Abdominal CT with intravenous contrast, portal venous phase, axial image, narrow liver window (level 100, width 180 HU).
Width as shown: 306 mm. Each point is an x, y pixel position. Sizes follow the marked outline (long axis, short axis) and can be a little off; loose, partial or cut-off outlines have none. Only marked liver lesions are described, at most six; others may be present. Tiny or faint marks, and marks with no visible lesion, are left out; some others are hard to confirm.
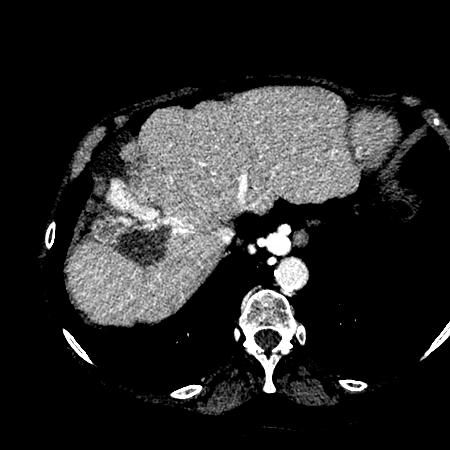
This slice shows a poorly enhancing, hypoattenuating mass lesion in the right liver lobe. It measures about 50 HU against about 120 HU in the liver around it. It is well circumscribed. It lies at (146, 248).